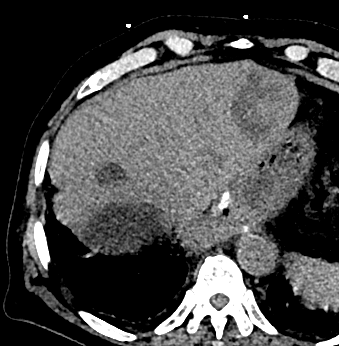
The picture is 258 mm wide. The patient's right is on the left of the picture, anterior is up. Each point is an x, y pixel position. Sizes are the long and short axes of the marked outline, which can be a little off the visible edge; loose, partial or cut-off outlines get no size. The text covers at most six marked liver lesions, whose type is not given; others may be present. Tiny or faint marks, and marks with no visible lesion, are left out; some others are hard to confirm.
CT abdomen, axial slice, liver window.
FINDINGS: Three focal liver lesions are marked on this slice. (1) Lesion, 63 x 39 mm, in the right hepatic lobe, at (117, 227). (2) Lesion, in the left hepatic lobe, at (244, 108). (3) 25 x 19 mm ovoid lesion in the right lobe, at (106, 174).
Impression: Multiple liver lesions in both lobes.